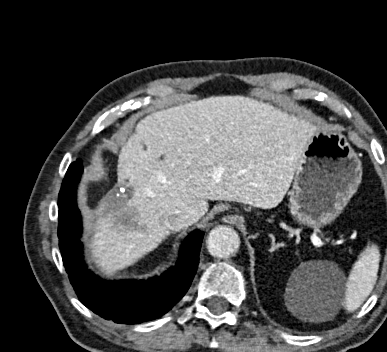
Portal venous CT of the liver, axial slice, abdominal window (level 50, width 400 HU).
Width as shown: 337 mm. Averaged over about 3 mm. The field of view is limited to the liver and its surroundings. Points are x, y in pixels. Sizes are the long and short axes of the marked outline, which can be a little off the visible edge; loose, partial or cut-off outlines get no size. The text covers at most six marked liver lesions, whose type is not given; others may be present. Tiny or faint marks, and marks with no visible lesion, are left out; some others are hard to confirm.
Description: Three marked liver lesions are seen on this slice. (1) Hypoattenuating lesion in the liver, at (129, 218). (2) Hypoattenuating focal lesion, in the liver, at (161, 157). This slice passes near its lower end. (3) Hypoattenuating focal lesion, 4 mm, in the liver, at (144, 147). At this size, lesion 3 is too small to characterize. Lesion 1 measures about 75 HU against about 135 HU in the liver around it.
Summary: Multiple liver lesions. All are hypoattenuating to the liver.